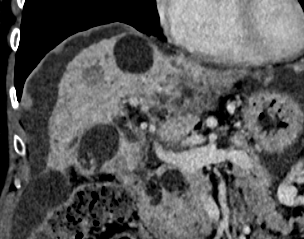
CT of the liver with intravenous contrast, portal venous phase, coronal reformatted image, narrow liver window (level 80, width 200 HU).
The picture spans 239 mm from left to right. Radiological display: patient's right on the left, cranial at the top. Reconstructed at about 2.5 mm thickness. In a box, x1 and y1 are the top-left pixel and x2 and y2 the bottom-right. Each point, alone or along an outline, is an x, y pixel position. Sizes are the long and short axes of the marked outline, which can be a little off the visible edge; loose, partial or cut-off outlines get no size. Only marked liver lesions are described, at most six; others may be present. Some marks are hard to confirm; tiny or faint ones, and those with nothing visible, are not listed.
This plane shows at least three marked liver lesions. (1) Lobulated hypoattenuating mass in the left lobe, at (188, 95). (2) Round hypoattenuating lesion, 34 by 30 mm, in the liver, outline 126,34 135,34 136,36 144,38 151,46 152,61 150,67 145,72 134,73 119,67 114,54 114,50 118,39 125,36. (3) Round hypoattenuating lesion, 19 by 17 mm, in the right hepatic lobe, outline 93,64 98,64 101,66 103,71 103,77 101,81 95,84 94,86 88,86 82,77 82,71 83,69. Lesion 1 is hypoattenuating to the liver parenchyma by about 25 HU (55 versus 80 HU). It is partially enhancing, ranging from about 25 to 80 HU. Its outline is notched, as when neighboring lesions touch.